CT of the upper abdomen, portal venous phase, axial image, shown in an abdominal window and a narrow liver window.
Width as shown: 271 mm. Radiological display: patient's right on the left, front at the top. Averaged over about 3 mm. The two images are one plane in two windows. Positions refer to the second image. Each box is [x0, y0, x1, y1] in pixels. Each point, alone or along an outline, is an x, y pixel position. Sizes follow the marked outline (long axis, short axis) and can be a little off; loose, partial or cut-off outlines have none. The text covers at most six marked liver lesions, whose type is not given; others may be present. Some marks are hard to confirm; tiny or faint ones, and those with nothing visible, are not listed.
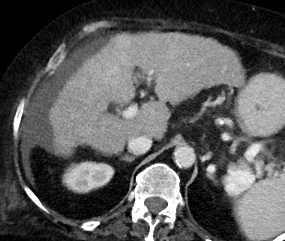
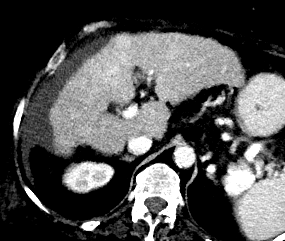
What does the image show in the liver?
There is a faintly hyperattenuating lesion in the liver. This slice passes near its lower end.
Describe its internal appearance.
Its attenuation is about 100 HU; the adjacent liver is about 90 HU.
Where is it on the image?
Location on the image: (104, 66).